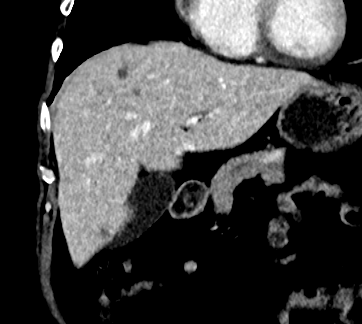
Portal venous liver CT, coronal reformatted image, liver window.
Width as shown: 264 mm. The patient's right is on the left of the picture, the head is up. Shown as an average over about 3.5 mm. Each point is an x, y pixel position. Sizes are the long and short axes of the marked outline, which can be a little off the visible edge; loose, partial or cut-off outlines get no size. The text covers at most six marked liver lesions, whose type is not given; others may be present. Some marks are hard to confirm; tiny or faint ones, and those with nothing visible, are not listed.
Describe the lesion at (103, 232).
Hypoattenuating lesion in the right lobe, about 7 mm. At this size it is too small to characterize.
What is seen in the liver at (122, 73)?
Hypoattenuating, poorly enhancing focal lesion in the right liver lobe, about 10 by 8 mm. It is hypoattenuating to the liver parenchyma by about 45 HU (55 versus 100 HU).
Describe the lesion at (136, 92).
Hypoattenuating lesion in the liver, about 6 mm. It is too small to characterize.